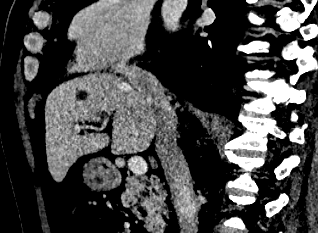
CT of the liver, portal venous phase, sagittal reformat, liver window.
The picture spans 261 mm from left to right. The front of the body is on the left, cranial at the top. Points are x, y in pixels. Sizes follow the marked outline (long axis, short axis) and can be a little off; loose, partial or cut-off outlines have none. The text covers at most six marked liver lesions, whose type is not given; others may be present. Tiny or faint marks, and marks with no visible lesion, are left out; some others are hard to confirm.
Description: There is a rounded hypoattenuating lesion in the left liver lobe, measuring about 1.0 x 0.9 cm. It is hypoattenuating to the liver parenchyma by about 105 HU (5 versus 110 HU). It is well circumscribed. It lies at (82, 95).
Conclusion: Rounded hypoattenuating lesion in the left liver lobe, 1.0 cm on this plane.